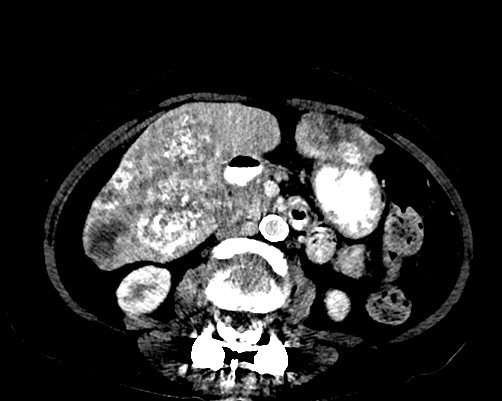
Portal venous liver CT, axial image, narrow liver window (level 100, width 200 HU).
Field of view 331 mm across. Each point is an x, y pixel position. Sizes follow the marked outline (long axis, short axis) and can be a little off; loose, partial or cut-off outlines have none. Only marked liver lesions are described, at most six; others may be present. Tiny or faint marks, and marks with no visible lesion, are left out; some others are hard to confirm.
{"findings": "Two marked liver lesions are seen on this slice. (1) Large lesion with heterogeneous enhancement, mainly in the right lobe, subcapsular, at (162, 196). (2) 50 by 25 mm lesion with heterogeneous contrast enhancement in the left hepatic lobe, at (350, 147).", "appearance": "Lesion 1's values run from about 60 to 200 HU.", "impression": "Multiple liver lesions in both lobes."}